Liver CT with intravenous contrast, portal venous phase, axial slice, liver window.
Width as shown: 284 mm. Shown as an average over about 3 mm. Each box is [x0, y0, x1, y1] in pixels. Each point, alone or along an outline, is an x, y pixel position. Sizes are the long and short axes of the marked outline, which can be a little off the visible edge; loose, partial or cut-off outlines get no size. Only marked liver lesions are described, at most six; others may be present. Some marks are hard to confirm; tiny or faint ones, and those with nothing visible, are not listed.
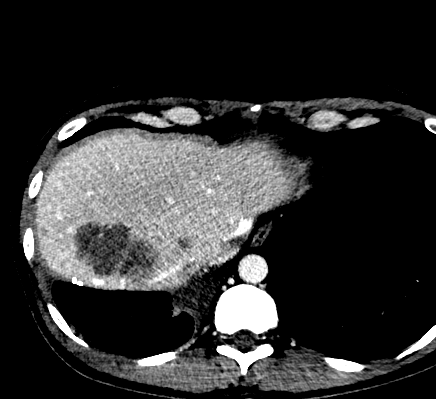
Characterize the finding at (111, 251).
Oval hypoattenuating, poorly enhancing lesion in the right liver lobe, toward the back, about 57 by 37 mm. It measures about 55 HU against about 115 HU in the liver around it.
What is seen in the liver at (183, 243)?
Hypoattenuating lesion in the liver. It is larger on the slices above.